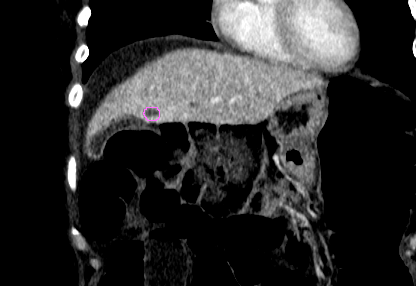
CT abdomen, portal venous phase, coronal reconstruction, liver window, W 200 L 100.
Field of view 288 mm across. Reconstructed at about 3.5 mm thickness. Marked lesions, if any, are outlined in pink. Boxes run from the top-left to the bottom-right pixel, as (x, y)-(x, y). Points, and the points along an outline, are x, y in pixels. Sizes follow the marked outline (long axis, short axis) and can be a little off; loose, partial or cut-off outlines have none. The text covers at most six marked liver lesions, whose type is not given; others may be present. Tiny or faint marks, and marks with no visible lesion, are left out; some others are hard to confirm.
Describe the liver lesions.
Hypoattenuating focal lesion in the liver, about 10 x 9 mm.
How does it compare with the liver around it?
Its attenuation is about 70 HU; the adjacent liver is about 130 HU. Its margin is well defined.